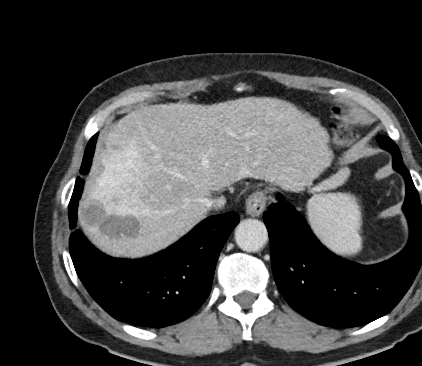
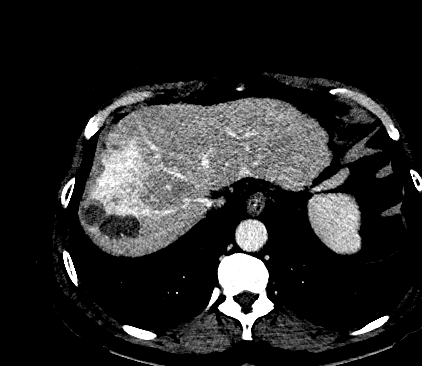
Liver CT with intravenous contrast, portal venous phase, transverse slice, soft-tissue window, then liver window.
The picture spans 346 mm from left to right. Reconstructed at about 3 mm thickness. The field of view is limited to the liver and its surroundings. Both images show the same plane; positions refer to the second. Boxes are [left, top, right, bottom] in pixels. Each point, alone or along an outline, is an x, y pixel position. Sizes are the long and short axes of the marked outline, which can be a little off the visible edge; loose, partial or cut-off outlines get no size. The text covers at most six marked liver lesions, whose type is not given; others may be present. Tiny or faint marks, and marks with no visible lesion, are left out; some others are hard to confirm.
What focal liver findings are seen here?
There is a lobulated hypoattenuating, poorly enhancing mass in the liver, measuring about 5.2 x 2.1 cm overall.
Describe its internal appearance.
It measures about 50 HU against about 110 HU in the liver around it. It could be a cluster of lesions or two adjacent lesions that have merged. It is well defined.
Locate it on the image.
Position: [80, 200, 139, 239].